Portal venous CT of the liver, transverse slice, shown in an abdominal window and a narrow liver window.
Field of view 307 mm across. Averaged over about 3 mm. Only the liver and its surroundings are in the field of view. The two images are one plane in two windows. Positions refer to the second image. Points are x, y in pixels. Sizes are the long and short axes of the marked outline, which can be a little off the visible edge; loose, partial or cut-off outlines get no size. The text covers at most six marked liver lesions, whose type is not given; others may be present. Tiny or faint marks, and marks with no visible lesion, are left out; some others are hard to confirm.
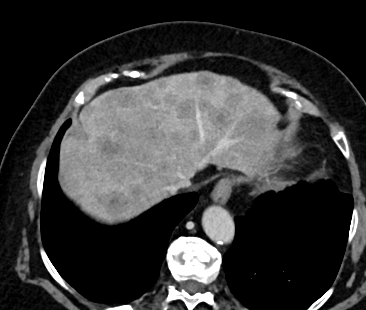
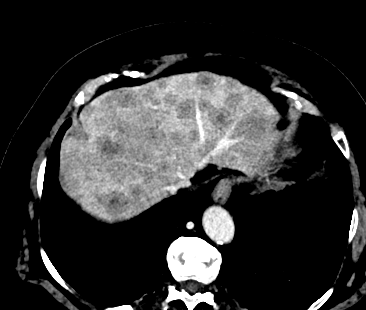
This slice shows at least six marked areas, which belong to at least three liver lesions. (1a) Large slightly hypoattenuating part mainly in the left lobe, at (251, 126). (1b) Hypoattenuating part in the right liver lobe, 3.8 x 2.0 cm overall, at (114, 203). (2) Poorly enhancing, hypoattenuating lesion, 2.3 x 1.7 cm, in the liver, at (109, 148). (1c) 2.1 x 1.5 cm ovoid hypoattenuating part in the left liver lobe, subcapsular, at (206, 81). (3a) Hypoattenuating part, in the left hepatic lobe, at (208, 146). It is larger on the slices above. (3b) Hypoattenuating part in the left liver lobe, at (194, 136). This slice passes near its lower end. Part 1a measures about 85 HU against about 100 HU in the liver around it. It could be a cluster of lesions or two adjacent lesions that have merged.